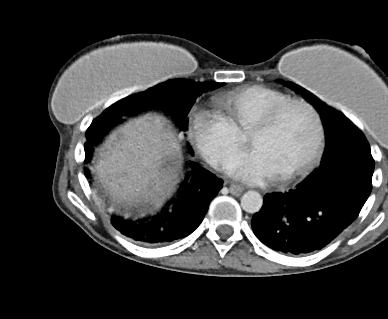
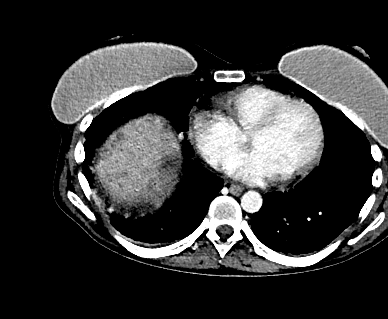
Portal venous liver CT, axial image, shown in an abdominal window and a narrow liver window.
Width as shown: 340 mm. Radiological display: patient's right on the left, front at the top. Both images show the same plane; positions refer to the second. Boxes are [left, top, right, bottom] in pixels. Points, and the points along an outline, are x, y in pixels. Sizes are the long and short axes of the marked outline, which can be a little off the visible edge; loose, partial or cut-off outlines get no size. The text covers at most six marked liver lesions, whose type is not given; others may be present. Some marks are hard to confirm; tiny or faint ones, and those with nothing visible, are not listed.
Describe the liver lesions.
This slice shows a hypoattenuating focal lesion in the right hepatic lobe. This slice passes near its upper end.
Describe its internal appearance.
It measures about 30 HU against about 75 HU in the liver around it.
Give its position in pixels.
Position: (169, 162).